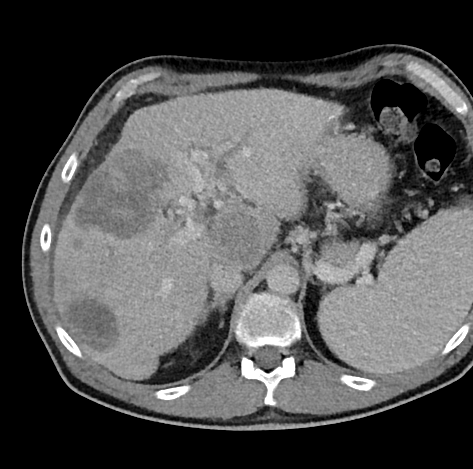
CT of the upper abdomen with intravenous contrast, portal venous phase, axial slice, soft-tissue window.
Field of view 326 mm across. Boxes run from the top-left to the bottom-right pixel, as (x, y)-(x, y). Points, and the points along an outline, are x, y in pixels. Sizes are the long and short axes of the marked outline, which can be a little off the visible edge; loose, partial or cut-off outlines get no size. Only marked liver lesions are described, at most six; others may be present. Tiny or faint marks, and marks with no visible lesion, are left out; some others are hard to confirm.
Findings: There are at least four marked areas on this slice; they are parts of at least two liver lesions. (1a) 75 by 54 mm hypoattenuating, poorly enhancing part mostly in the right hepatic lobe, outline (128, 149) (137, 150) (149, 158) (159, 159) (167, 166) (168, 178) (156, 193) (158, 207) (154, 219) (145, 229) (127, 238) (119, 238) (97, 228) (86, 229) (79, 226) (74, 220) (74, 209) (80, 193) (89, 177) (110, 157). (1b) 43 by 38 mm hypoattenuating part in the liver, outline (237, 210) (242, 210) (255, 219) (263, 238) (263, 248) (260, 255) (253, 263) (247, 265) (226, 262) (218, 258) (213, 250) (209, 237) (209, 221) (212, 218). (2) Oval hypoattenuating lesion, 43 by 32 mm, in the right hepatic lobe, outline (85, 297) (93, 298) (103, 303) (112, 311) (115, 316) (118, 332) (117, 338) (112, 346) (104, 350) (93, 349) (81, 343) (74, 337) (65, 324) (64, 311) (67, 305) (76, 299). (1c) 5 mm hypoattenuating part in the right lobe, within (74, 241)-(80, 246). Part 1a measures about 45 HU against about 85 HU in the liver around it.
Summary: Multiple liver lesions, up to 7.5 cm here. All are hypoattenuating to the liver.